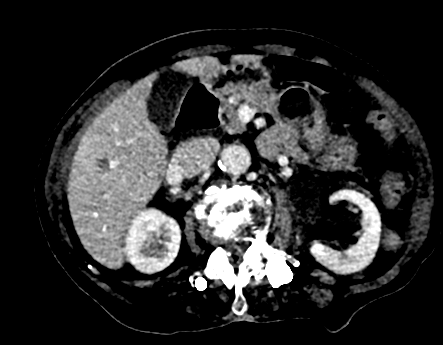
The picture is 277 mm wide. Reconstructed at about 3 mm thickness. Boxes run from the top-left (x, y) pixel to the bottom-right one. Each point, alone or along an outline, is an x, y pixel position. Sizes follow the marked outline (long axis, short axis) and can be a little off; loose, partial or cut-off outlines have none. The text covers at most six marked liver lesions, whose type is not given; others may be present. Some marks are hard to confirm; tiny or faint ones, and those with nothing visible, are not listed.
CT abdomen with intravenous contrast, portal venous phase, transverse slice, narrow liver window (level 90, width 150 HU).
{"findings": "There is a hypoattenuating lesion in the right liver lobe, measuring about 0.6 cm.", "position": "(99, 159) to (107, 167).", "impression": "Hypoattenuating lesion, 6 mm, in the right liver lobe."}